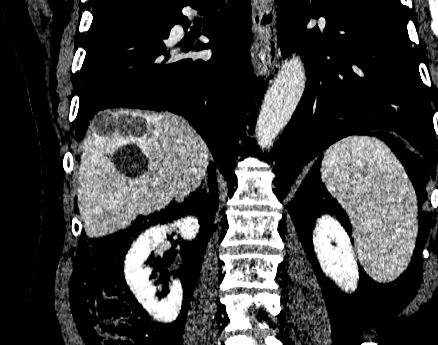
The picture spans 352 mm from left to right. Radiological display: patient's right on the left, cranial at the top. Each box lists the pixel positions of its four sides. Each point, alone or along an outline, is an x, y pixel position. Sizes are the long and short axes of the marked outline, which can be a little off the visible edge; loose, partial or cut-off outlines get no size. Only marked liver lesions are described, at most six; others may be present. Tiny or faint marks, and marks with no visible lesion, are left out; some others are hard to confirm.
CT of the liver with intravenous contrast, portal venous phase, coronal reconstruction, narrow liver window (level 90, width 180 HU).
This plane shows at least two marked liver lesions. (1) Hypoattenuating, poorly enhancing lesion, 50 by 21 mm, in the right liver lobe, subcapsular, outline (102, 111) (111, 111) (116, 115) (118, 115) (119, 113) (130, 113) (131, 115) (134, 116) (143, 117) (148, 123) (150, 123) (153, 126) (152, 135) (151, 136) (145, 135) (121, 136) (117, 134) (111, 136) (99, 135) (93, 129) (92, 120) (97, 113). (2) Round hypoattenuating mass, 30 by 26 mm, in the right hepatic lobe, outline (129, 143) (134, 143) (147, 159) (147, 170) (143, 172) (141, 175) (135, 177) (124, 175) (118, 170) (113, 161) (113, 156) (117, 149) (119, 147) (128, 145). Lesion 1 is hypoattenuating to the liver parenchyma by about 60 HU (60 versus 120 HU).